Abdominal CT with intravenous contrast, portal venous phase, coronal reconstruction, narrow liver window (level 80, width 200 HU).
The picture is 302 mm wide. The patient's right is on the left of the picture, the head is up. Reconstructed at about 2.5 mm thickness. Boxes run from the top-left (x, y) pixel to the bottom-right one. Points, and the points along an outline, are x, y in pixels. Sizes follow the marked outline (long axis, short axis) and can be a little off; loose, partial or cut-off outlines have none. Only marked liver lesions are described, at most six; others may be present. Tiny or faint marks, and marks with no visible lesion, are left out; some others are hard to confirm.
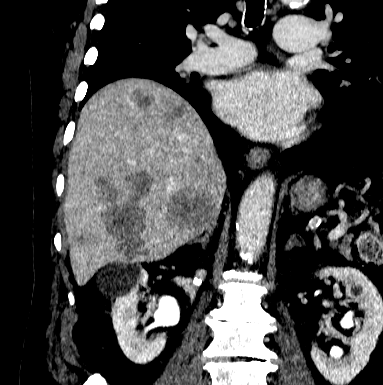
Findings: There are five marked areas on this plane; they are parts of four liver lesions. (1a) Poorly enhancing, hypoattenuating part, 7.2 x 3.8 cm overall, in the right hepatic lobe, within (97, 171) to (154, 260). (1b) Rounded hypoattenuating part, 4.4 x 3.9 cm, mainly in the right lobe, within (166, 185) to (216, 233). (2) Hypoattenuating focal lesion, in the right lobe, at (175, 111). This plane passes near its edge. (3) Poorly enhancing, hypoattenuating lesion in the right lobe, at (144, 101). Only its margin lies in this plane. (4) Hypoattenuating focal lesion in the right lobe, at (81, 239). Part 1a measures about 60 HU against about 95 HU in the liver around it. Its outline is notched, as when neighboring lesions touch.
IMPRESSION: Multiple liver lesions in the right lobe, up to 7.2 cm here. All are hypoattenuating to the liver.